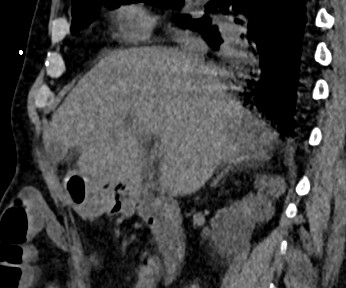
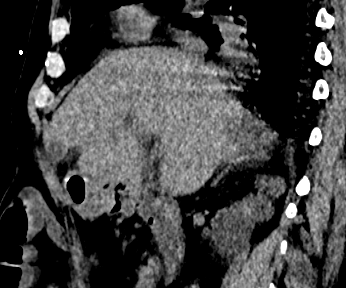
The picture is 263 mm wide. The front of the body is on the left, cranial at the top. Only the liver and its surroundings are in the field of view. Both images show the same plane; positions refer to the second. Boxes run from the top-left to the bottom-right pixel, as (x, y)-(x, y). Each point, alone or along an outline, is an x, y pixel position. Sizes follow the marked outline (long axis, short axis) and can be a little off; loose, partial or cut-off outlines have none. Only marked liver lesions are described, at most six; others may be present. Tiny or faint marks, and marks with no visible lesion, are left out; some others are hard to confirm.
Abdominal CT, sagittal reformat, shown in an abdominal window and a narrow liver window.
{"findings": "This plane shows two marked liver lesions. (1) Lesion, in the right hepatic lobe, posteriorly, at (247, 128). This plane passes near its edge. (2) Rounded focal lesion, 1.3 x 1.2 cm, in the left liver lobe, outline (53, 142) (59, 143) (63, 149) (63, 154) (60, 157) (53, 158) (50, 156) (48, 149).", "impression": "Two liver lesions in both lobes on this plane."}